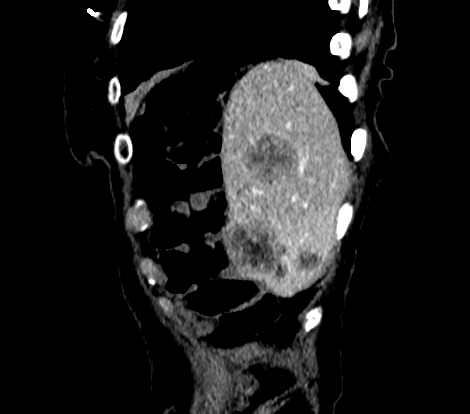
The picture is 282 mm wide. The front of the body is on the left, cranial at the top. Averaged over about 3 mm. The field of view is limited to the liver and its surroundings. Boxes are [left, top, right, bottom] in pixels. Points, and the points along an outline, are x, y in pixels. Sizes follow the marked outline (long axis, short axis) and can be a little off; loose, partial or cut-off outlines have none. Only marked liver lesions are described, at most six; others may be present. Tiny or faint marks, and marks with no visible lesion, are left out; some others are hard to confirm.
CT abdomen, portal venous phase, sagittal reformatted image, narrow liver window (level 90, width 180 HU).
Description: This plane shows three marked liver lesions. (1) Oval hypoattenuating lesion, 4.2 x 3.1 cm, in the right liver lobe, within [228, 222, 285, 276]. (2) Round hypoattenuating mass lesion, 3.2 x 2.9 cm, in the right liver lobe, within [244, 135, 296, 182]. (3) 1.3 x 1.2 cm hypoattenuating lesion in the right liver lobe, within [299, 252, 319, 269]. Lesion 1's attenuation is about 65 HU; the adjacent liver is about 115 HU. It is partially enhancing, ranging from about 30 to 95 HU.
Conclusion: Multiple liver lesions in the right lobe, up to 4.2 cm here. All are hypoattenuating to the liver.